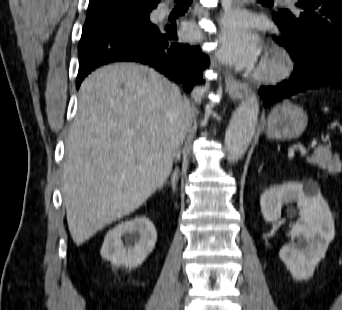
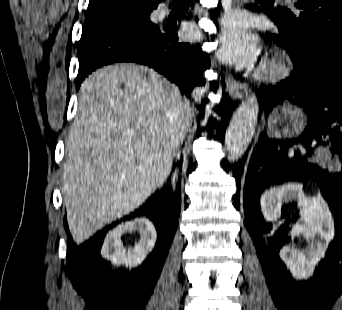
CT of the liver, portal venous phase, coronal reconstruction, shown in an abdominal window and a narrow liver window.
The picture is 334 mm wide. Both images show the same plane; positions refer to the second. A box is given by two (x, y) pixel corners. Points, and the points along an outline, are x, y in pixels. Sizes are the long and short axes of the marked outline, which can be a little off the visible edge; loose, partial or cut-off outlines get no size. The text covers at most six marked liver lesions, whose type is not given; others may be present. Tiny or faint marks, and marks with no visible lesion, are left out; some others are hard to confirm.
Three marked liver lesions are seen on this plane. (1) Hypoattenuating lesion, in the right liver lobe, subcapsular, at (168, 87). (2) Hypoattenuating focal lesion, in the right lobe, at (122, 86). This plane passes near its edge. (3) Hypoattenuating lesion, in the right liver lobe, at (144, 75). Only its margin lies in this plane. Lesion 1 measures about 60 HU against about 85 HU in the liver around it.